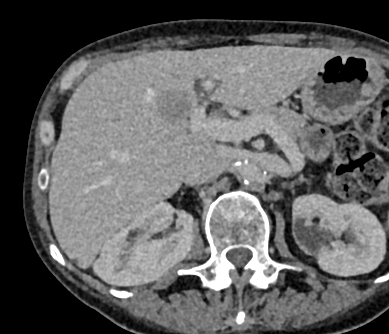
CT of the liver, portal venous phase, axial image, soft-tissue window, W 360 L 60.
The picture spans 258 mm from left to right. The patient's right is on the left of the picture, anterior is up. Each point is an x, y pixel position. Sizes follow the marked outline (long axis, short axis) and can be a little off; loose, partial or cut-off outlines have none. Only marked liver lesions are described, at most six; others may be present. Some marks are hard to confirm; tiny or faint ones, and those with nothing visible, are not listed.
- Findings: Rounded hypoattenuating lesion in the liver, about 25 x 24 mm.
- Appearance: It measures about 65 HU against about 95 HU in the liver around it.
- Impression: Rounded hypoattenuating lesion in the liver, up to 2.5 cm here.